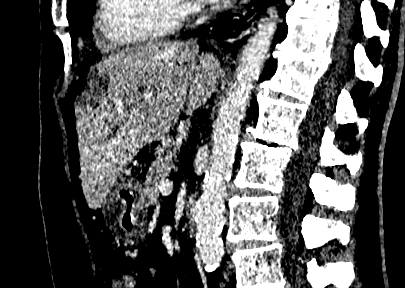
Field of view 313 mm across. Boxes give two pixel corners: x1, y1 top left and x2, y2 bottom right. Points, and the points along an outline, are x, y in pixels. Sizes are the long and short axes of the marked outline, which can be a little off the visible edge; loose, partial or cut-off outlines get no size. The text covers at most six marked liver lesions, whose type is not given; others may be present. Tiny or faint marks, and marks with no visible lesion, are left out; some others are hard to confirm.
Portal venous CT of the liver, sagittal reconstruction, narrow liver window (level 90, width 150 HU).
FINDINGS: A poorly enhancing, hypoattenuating mass lesion is seen in the left liver lobe, subcapsular; it measures about 3.3 x 2.2 cm on this plane. Its attenuation is about 55 HU; the adjacent liver is about 95 HU. It lies within x1=76 y1=69 x2=109 y2=108.
Impression: Poorly enhancing, hypoattenuating mass lesion in the left liver lobe, 3.3 cm on this plane.